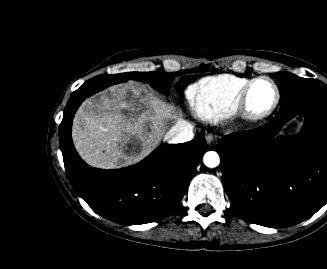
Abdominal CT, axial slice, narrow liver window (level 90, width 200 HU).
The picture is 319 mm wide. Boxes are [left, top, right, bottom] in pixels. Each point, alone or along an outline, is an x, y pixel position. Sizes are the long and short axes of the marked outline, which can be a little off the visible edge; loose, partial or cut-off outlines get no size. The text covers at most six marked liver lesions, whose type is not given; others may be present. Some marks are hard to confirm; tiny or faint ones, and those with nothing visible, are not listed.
Description: This slice shows five marked areas, which belong to two liver lesions. (1a) Hypoattenuating part mainly in the right lobe, at (131, 103). (1b) 26 by 24 mm hypoattenuating part in the right hepatic lobe, within [119, 132, 142, 156]. (1c) 16 by 11 mm oval hypoattenuating part in the liver, within [142, 120, 152, 136]. (2) Ovoid hypoattenuating lesion, 13 by 8 mm, in the liver, within [166, 119, 175, 128]. (1d) 10 by 8 mm rounded hypoattenuating part in the right hepatic lobe, subcapsular, within [117, 158, 126, 165]. Part 1a measures about 85 HU against about 105 HU in the liver around it.
IMPRESSION: Multiple liver lesions. All are hypoattenuating to the liver.